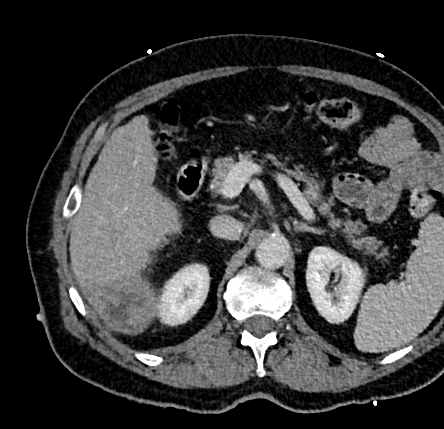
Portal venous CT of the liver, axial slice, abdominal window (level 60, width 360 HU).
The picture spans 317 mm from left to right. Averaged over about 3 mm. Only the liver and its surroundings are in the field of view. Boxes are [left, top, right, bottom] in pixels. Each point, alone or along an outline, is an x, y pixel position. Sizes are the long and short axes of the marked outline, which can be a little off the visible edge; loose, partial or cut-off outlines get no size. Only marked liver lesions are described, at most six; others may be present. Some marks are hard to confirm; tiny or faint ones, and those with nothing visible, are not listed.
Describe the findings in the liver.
This slice shows a hypoattenuating lesion in the right liver lobe, toward the back.
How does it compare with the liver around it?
It measures about 45 HU against about 75 HU in the liver around it. It is partially enhancing, ranging from about 10 to 70 HU.
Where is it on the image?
Position: (121, 304).